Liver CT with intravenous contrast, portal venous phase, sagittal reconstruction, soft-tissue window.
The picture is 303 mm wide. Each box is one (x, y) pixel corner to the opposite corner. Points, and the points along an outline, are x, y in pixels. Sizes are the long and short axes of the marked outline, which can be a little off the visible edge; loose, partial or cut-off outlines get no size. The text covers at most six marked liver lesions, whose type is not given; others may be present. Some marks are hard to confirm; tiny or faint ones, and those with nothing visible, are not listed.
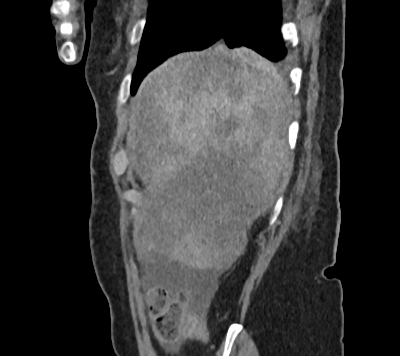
FINDINGS: This plane shows at least four marked areas that join into one lesion outside it. (1a) Large lobulated poorly enhancing, hypoattenuating part in the right liver lobe, at (211, 198). (1b) Large lobulated hypoattenuating part in the right lobe, at (150, 144). (1c) Lobulated hypoattenuating, poorly enhancing part in the right liver lobe, at (203, 72). (1d) 20 by 13 mm ovoid hypoattenuating part in the right lobe, toward the back, outline 254,106 261,106 265,108 268,112 268,123 264,130 261,130 259,125 253,118. Part 1a measures about 35 HU against about 70 HU in the liver around it. It may consist of adjoining lesions.